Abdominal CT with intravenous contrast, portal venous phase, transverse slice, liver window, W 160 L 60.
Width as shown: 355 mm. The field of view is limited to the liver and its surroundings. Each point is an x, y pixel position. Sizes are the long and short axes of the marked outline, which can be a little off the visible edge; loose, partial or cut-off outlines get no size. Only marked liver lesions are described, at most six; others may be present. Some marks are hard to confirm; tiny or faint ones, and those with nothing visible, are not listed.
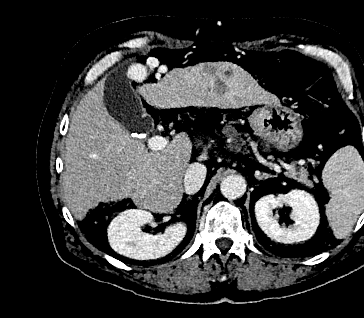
One marked liver lesion appears as two separate parts on this slice. (1a) Lobulated hypoattenuating part in the left lobe, 2.8 x 1.6 cm overall, at (220, 87). (1b) Hypoattenuating part, in the left hepatic lobe, at (211, 70). Part 1a measures about 55 HU against about 80 HU in the liver around it. It may consist of adjoining lesions.